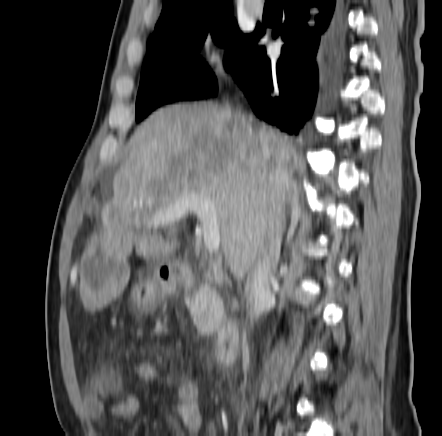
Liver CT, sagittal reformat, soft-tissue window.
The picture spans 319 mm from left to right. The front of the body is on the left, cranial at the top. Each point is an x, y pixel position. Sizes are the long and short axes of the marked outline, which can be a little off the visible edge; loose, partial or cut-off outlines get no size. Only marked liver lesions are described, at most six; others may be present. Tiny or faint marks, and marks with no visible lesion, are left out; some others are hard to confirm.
There are three marked areas on this plane; they are parts of two liver lesions. (1a) Large hypoattenuating part in the liver, at (207, 154). (2) Large hypoattenuating lesion, in the left liver lobe, at (99, 268). (1b) Hypoattenuating part in the liver, at (290, 161). Part 1a's attenuation is about 60 HU; the adjacent liver is about 85 HU. It could be a cluster of lesions or two adjacent lesions that have merged.